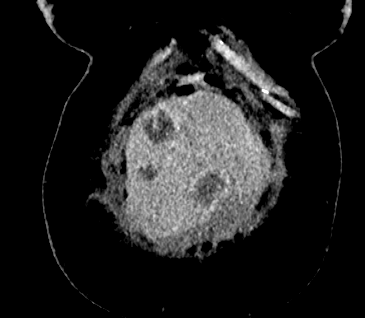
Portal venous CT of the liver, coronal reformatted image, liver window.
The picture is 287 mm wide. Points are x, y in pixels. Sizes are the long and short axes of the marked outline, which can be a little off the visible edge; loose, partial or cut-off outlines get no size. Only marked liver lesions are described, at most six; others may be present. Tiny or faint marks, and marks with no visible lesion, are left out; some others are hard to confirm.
- Findings: Three focal liver lesions are marked on this plane. (1) Hypoattenuating lesion, 28 x 23 mm, in the liver, at (209, 189). (2) Rounded hypoattenuating lesion, 25 x 24 mm, in the liver, at (159, 128). (3) 14 x 12 mm round hypoattenuating lesion in the liver, at (147, 173).
- Appearance: Lesion 1 measures about 50 HU against about 80 HU in the liver around it.
- Impression: Multiple liver lesions, up to 2.8 cm here. All are hypoattenuating to the liver.